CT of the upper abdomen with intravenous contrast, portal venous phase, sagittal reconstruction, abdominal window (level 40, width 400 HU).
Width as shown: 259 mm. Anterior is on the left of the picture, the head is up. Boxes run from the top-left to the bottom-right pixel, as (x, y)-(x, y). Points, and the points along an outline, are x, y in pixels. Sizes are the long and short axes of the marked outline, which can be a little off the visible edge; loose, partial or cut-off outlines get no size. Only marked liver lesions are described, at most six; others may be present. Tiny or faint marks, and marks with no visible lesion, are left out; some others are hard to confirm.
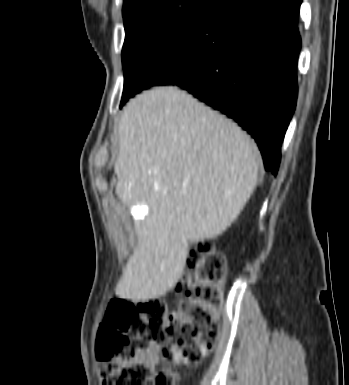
FINDINGS: There is a markedly hyperattenuating focal lesion in the right hepatic lobe, measuring about 15 by 12 mm. It contains markedly hyperattenuating material (over 300 HU) at (139, 212). Its edge follows (136, 202) (145, 202) (145, 205) (147, 206) (147, 214) (145, 215) (145, 218) (133, 218) (132, 206) (135, 206).
Impression: Markedly hyperattenuating focal lesion, 1.5 cm, in the right hepatic lobe.